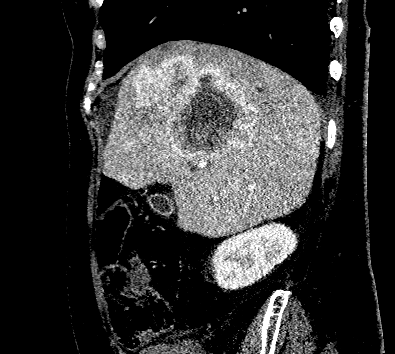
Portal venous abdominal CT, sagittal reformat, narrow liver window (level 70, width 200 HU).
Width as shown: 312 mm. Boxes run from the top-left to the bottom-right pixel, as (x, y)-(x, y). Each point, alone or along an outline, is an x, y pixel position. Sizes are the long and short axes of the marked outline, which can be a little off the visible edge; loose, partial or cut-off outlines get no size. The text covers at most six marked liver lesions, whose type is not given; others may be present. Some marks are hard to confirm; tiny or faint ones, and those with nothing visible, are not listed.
This plane shows a large lobulated lesion with heterogeneous contrast enhancement mostly in the right hepatic lobe. It enhances only in part, measuring from about 15 to 135 HU. It could be a cluster of lesions or two adjacent lesions that have merged. Location on the image: (206, 113).